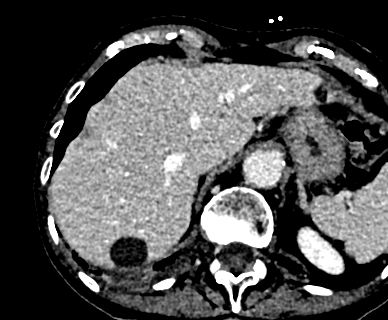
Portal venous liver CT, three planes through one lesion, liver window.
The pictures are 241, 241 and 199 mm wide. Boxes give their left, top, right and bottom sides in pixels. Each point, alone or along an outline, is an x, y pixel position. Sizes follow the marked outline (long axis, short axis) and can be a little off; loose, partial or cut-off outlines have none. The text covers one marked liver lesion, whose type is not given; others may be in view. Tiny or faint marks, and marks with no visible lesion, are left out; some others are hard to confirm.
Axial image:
There is a rounded hypoattenuating lesion in the right hepatic lobe, toward the back, measuring about 23 x 20 mm. It measures about 10 HU against about 105 HU in the liver around it. It is well circumscribed. Position: left=111, top=238, right=146, bottom=267.
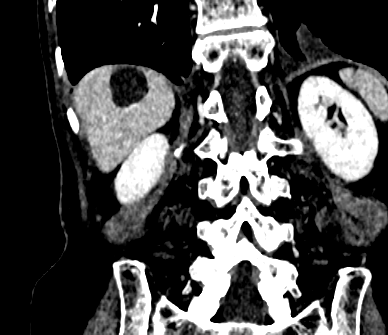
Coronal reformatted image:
26 x 24 mm. Location on the image: left=111, top=68, right=146, bottom=107.
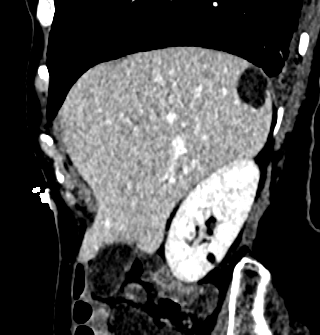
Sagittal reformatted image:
26 x 19 mm. Its bounding box is left=238, top=68, right=267, bottom=107.
Summary: The lesion is 2.3 x 1.9 x 2.5 cm in extent (transverse x anteroposterior x craniocaudal), about 5.6 mL.